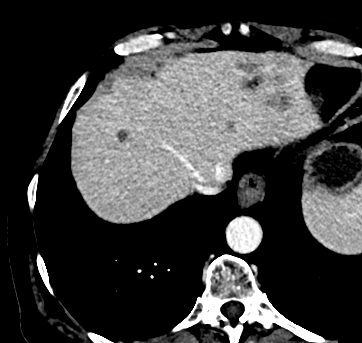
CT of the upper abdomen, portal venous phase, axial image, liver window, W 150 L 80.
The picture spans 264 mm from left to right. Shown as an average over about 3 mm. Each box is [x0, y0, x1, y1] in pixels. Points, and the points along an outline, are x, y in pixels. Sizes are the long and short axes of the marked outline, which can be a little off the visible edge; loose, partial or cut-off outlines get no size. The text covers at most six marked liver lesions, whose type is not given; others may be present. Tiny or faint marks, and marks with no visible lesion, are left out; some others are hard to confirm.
{"findings": "Five marked liver lesions are seen on this slice. (1) Hypoattenuating lesion, 2.6 x 1.9 cm, in the left hepatic lobe, outline 246,56 257,57 262,62 260,71 263,76 263,81 258,87 253,90 248,90 242,87 242,82 245,74 237,67 237,62. (2) Round hypoattenuating lesion, 1.8 x 1.6 cm, in the left lobe, outline 278,89 287,93 290,97 290,105 285,110 278,110 267,104 268,96. (3) Hypoattenuating lesion, 0.9 cm, in the liver, outline 121,130 126,131 128,134 127,138 124,141 120,141 117,137 117,133. (4) 0.6 cm hypoattenuating lesion in the left lobe, within [228, 122, 233, 129]. (5) 0.3 cm hypoattenuating focal lesion in the left liver lobe, outline 276,77 278,77 278,80 276,80. At this size, lesions 3, 4 and 5 are too small to characterize.", "appearance": "Lesion 1's attenuation is about 75 HU; the adjacent liver is about 105 HU. It is partially enhancing, ranging from about 35 to 100 HU.", "impression": "Five liver lesions, the largest 2.6 cm on this slice. All are hypoattenuating to the liver."}